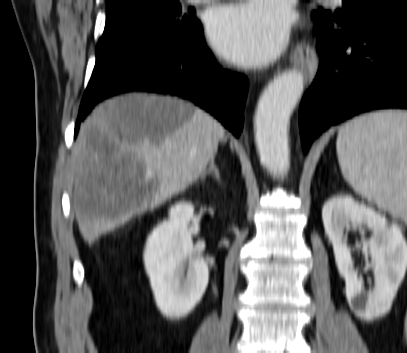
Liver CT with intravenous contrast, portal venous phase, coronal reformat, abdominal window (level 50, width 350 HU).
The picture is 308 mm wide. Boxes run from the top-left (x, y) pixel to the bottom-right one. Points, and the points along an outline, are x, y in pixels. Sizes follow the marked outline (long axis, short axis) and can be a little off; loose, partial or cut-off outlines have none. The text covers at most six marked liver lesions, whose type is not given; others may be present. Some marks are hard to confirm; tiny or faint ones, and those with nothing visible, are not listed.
Findings: Large lobulated hypoattenuating mass lesion in the right hepatic lobe, subcapsular. Its attenuation is about 30 HU; the adjacent liver is about 85 HU. It may consist of adjoining lesions. Position: (108, 181).
IMPRESSION: Large lobulated hypoattenuating mass lesion in the right hepatic lobe on this plane.